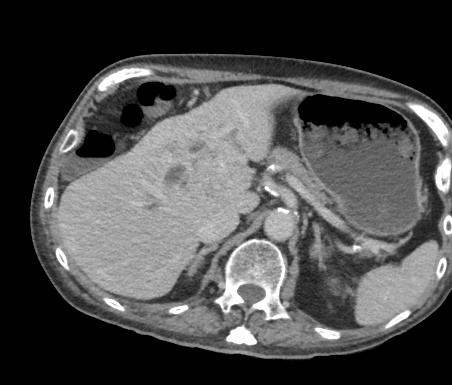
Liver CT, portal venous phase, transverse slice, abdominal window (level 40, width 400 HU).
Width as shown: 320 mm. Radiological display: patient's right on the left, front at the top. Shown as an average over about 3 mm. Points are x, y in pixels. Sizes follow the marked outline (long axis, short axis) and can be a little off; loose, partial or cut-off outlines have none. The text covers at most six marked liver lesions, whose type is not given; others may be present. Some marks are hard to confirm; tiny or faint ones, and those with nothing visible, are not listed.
Description: This slice shows a large mass lesion with heterogeneous contrast enhancement in the liver. It enhances only in part, measuring from about 35 to 120 HU. Location on the image: (196, 171).
Summary: Large mass lesion with heterogeneous contrast enhancement in the liver on this slice.